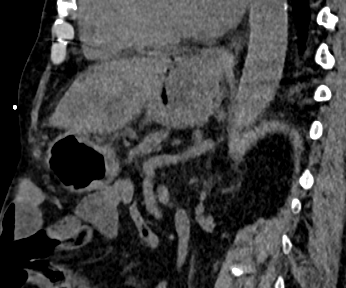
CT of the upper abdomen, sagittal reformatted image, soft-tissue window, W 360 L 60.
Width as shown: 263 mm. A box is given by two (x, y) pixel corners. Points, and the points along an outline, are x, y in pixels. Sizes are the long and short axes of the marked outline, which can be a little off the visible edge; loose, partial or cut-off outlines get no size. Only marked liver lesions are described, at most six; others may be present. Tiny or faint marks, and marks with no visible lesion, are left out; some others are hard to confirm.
- Findings: There is a mass in the left liver lobe.
- Appearance: It may consist of adjoining lesions.
- Position: (80, 102).
- Impression: Mass in the left liver lobe on this plane.